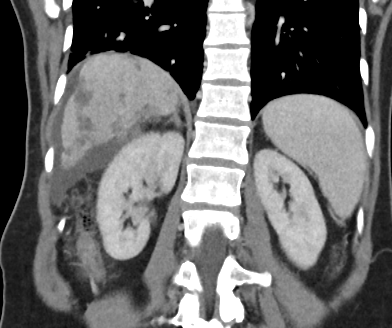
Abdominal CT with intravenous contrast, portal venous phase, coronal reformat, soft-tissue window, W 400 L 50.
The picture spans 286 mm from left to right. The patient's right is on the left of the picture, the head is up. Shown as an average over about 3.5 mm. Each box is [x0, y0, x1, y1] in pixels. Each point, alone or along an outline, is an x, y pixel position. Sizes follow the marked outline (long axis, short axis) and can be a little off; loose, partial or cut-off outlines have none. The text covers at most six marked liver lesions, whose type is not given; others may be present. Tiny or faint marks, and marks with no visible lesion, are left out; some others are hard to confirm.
FINDINGS: At least six marked liver lesions are seen on this plane. (1) 2.3 x 1.2 cm hypoattenuating, poorly enhancing lesion in the right liver lobe, outline 79,115 88,117 92,122 94,126 94,129 91,132 91,135 94,139 93,143 84,143 83,145 81,145 78,140 81,136 77,121. (2) Poorly enhancing, hypoattenuating lesion, in the right lobe, at (82, 97). This plane passes near its edge. (3) Poorly enhancing, hypoattenuating lesion in the right hepatic lobe, at (147, 110). (4) 0.7 x 0.5 cm hypoattenuating focal lesion in the right hepatic lobe, outline 114,122 118,126 117,131 113,131 112,129 112,124. (5) Hypoattenuating focal lesion in the right liver lobe, at (68, 153). (6) Hypoattenuating lesion, 0.4 cm, in the right liver lobe, outline 135,65 138,65 139,68 136,68. Lesions 4 and 6 are too small to characterize. Lesion 1 is hypoattenuating to the liver parenchyma by about 45 HU (50 versus 95 HU).
IMPRESSION: Multiple liver lesions in the right lobe. All are hypoattenuating to the liver.